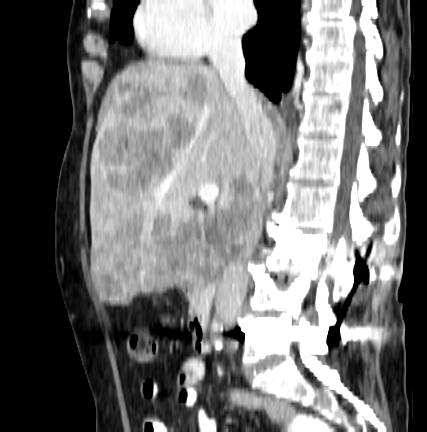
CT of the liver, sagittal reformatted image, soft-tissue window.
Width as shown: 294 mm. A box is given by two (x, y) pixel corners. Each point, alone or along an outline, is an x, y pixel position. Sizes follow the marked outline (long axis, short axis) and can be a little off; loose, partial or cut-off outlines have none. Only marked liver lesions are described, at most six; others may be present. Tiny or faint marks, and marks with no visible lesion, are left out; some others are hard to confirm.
This plane shows five marked areas, which belong to two liver lesions. (1a) Large hypoattenuating part in the liver, at (192, 253). (1b) Lobulated hypoattenuating part in the left liver lobe, 72 by 49 mm overall, outline (169, 113) (183, 113) (193, 127) (191, 139) (174, 153) (169, 174) (153, 178) (149, 187) (136, 195) (109, 187) (107, 175) (116, 166) (102, 165) (97, 152) (103, 131) (117, 127) (118, 122) (157, 131). (1c) Hypoattenuating part, in the left lobe, at (138, 99). (1d) Hypoattenuating part, 27 by 19 mm, in the left hepatic lobe, outline (192, 70) (198, 70) (198, 73) (204, 74) (204, 78) (206, 79) (207, 95) (205, 104) (202, 105) (202, 108) (199, 108) (198, 104) (190, 104) (189, 99) (183, 99) (183, 96) (180, 95) (181, 87) (185, 86) (187, 74) (191, 74). (2) Hypoattenuating focal lesion, in the left hepatic lobe, at (139, 67). Part 1a's attenuation is about 90 HU; the adjacent liver is about 130 HU. Its attenuation is heterogeneous, from about 55 to 125 HU. Its outline is notched, as when neighboring lesions touch.